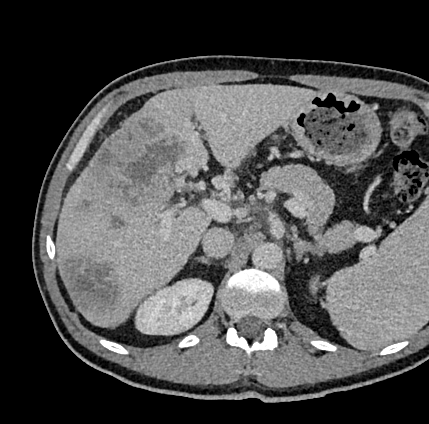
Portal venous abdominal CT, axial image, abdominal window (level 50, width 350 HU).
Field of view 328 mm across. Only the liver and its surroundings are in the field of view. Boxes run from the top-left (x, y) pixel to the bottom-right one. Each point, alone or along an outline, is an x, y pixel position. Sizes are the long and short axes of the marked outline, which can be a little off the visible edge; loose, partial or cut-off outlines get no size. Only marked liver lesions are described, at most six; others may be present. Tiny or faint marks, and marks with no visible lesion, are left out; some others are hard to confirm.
This slice shows four marked areas, which belong to two liver lesions. (1a) Hypoattenuating part, 8.0 x 6.1 cm, mostly in the right hepatic lobe, within (87, 118) to (184, 207). (2) 5.5 x 4.1 cm oval hypoattenuating, poorly enhancing mass in the right liver lobe, posteriorly, subcapsular, within (61, 255) to (119, 314). (1b) 1.1 x 1.0 cm rounded hypoattenuating part in the right hepatic lobe, within (111, 216) to (124, 228). (1c) Hypoattenuating, poorly enhancing part in the right hepatic lobe, at (85, 205). Part 1a's attenuation is about 60 HU; the adjacent liver is about 90 HU.